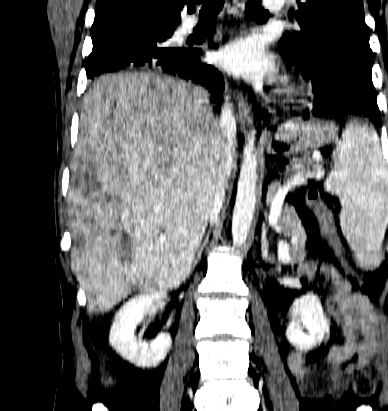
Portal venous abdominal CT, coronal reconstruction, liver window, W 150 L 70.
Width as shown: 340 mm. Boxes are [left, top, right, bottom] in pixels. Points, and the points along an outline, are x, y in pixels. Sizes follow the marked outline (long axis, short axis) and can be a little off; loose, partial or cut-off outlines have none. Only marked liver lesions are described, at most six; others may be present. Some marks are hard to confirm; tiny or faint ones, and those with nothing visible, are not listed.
At least four marked liver lesions are seen on this plane. (1) Hypoattenuating lesion, in the right hepatic lobe, at (86, 179). This plane passes near its edge. (2) 2.7 x 1.3 cm hypoattenuating focal lesion in the right lobe, within [118, 233, 132, 263]. (3) Poorly enhancing, hypoattenuating lesion in the right hepatic lobe, at (79, 240). (4) Hypoattenuating lesion, 0.9 x 0.6 cm, in the right lobe, within [149, 79, 155, 88]. Lesion 1 is hypoattenuating to the liver parenchyma by about 25 HU (65 versus 90 HU). Its outline is notched, as when neighboring lesions touch.